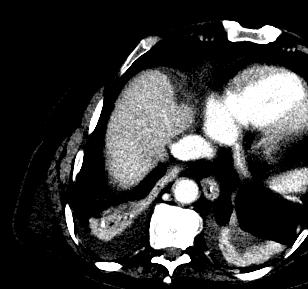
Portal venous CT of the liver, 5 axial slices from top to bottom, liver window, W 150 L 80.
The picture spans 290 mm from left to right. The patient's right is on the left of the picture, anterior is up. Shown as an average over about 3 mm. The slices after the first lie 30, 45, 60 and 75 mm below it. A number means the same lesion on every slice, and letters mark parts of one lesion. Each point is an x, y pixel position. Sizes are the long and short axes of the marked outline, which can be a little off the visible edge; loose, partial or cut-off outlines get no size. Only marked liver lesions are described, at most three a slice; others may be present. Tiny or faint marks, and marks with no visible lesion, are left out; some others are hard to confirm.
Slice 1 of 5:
No marked lesion here. The liver measures about 105 HU.
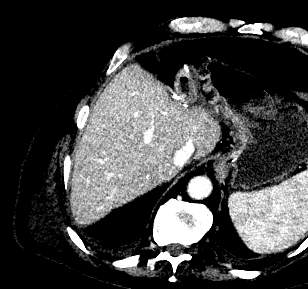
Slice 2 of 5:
No liver lesion is outlined on this slice. The liver measures about 110 HU.
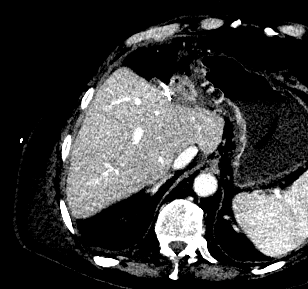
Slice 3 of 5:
No marked lesion here. The liver measures about 105 HU.
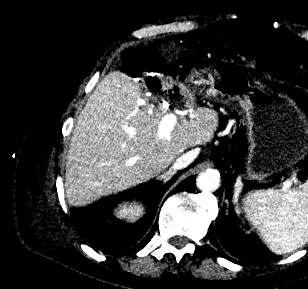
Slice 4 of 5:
No liver lesion is outlined on this slice. The liver measures about 105 HU.
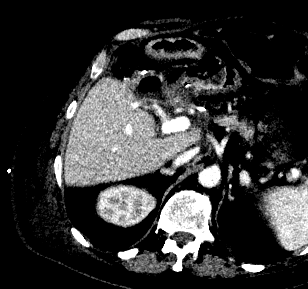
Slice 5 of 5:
No focal liver lesion is marked on this slice. Liver attenuation is about 105 HU.
Impression: No focal liver lesion is marked in this scan.